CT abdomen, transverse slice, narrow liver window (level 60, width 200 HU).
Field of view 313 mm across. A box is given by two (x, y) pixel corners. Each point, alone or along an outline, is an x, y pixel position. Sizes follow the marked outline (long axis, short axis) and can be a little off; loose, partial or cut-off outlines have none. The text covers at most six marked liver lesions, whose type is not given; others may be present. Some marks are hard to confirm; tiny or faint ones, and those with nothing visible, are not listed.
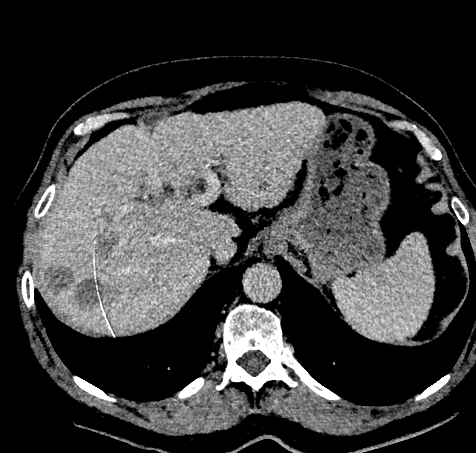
{"findings": "There are three marked areas on this slice; they are parts of two liver lesions. (1a) Hypoattenuating part in the right liver lobe, posteriorly, at (90, 292). (1b) Round hypoattenuating part, 20 by 19 mm, in the right hepatic lobe, within (44, 265)-(72, 292). (2) Hypoattenuating focal lesion, 19 by 14 mm, in the right liver lobe, within (97, 228)-(119, 256).", "appearance": "Part 1a measures about 50 HU against about 85 HU in the liver around it.", "impression": "Multiple liver lesions in the right lobe. All are hypoattenuating to the liver."}